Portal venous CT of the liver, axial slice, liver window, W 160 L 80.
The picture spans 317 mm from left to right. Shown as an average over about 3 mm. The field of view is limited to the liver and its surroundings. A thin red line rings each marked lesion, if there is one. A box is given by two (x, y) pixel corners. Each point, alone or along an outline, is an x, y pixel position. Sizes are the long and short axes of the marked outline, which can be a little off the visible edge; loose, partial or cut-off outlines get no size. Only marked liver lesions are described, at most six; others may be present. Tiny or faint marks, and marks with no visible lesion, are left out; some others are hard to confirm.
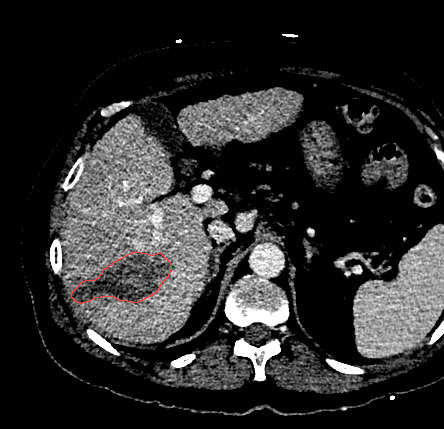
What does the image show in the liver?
A poorly enhancing, hypoattenuating mass is seen in the right liver lobe; it measures about 74 by 33 mm on this slice.
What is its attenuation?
It is hypoattenuating to the liver parenchyma by about 40 HU (45 versus 85 HU).